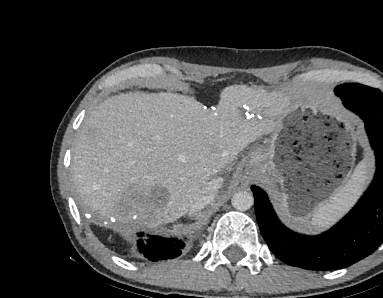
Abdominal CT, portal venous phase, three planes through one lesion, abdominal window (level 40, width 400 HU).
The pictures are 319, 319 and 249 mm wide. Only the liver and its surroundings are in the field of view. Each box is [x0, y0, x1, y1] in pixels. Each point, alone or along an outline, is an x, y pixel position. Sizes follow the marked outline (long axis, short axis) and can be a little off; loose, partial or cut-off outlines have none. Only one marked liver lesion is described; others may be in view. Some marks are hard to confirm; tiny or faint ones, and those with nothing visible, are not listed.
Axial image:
This slice shows an ovoid poorly enhancing, hypoattenuating lesion in the right hepatic lobe, posteriorly, about 47 x 34 mm. It measures about 60 HU against about 90 HU in the liver around it. Its edge follows 132,184 138,184 144,186 160,185 166,188 168,191 169,199 166,205 158,212 157,217 154,221 148,223 142,223 135,218 126,221 116,209 115,203 122,191 126,187.
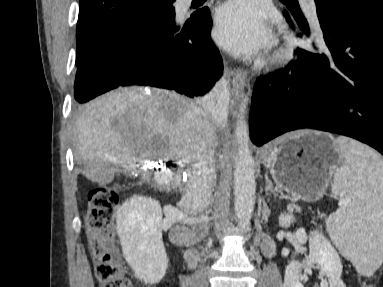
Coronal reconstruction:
55 x 37 mm overall. Its edge follows 136,107 145,107 147,109 146,121 153,133 162,133 167,135 167,152 163,157 158,158 157,160 135,160 130,157 122,144 119,135 112,130 110,126 112,118.
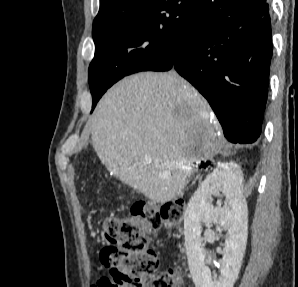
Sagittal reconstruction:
53 x 37 mm overall. Outline: 182,101 190,104 198,118 210,120 215,125 216,133 222,140 222,144 211,156 199,158 198,160 188,160 183,157 182,149 185,144 186,125 183,121 175,118 173,114 175,104.
IMPRESSION: The lesion spans 50 mm transverse, 43 mm anteroposterior and 51 mm craniocaudal, volume about 33 mL.